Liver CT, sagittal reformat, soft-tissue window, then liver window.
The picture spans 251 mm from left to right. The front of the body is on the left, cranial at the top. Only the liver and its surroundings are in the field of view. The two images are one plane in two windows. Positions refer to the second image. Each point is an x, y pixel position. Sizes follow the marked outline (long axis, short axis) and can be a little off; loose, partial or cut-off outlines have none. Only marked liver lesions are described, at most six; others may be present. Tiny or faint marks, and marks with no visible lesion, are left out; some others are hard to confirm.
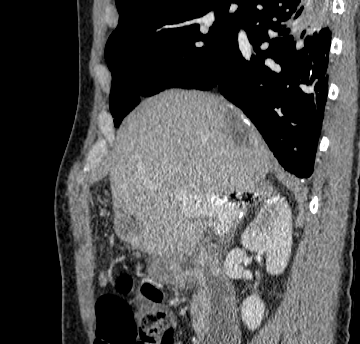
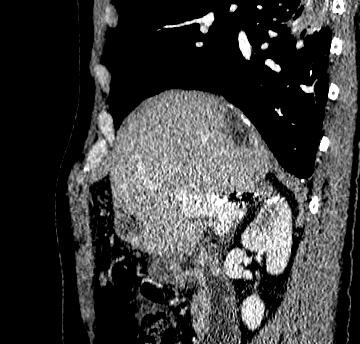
Description: Two marked liver lesions are seen on this plane. (1) 30 by 18 mm ovoid hypoattenuating lesion in the right liver lobe, posteriorly, subcapsular, at (234, 126). (2) 19 by 17 mm round hypoattenuating lesion in the liver, subcapsular, at (128, 225). Lesion 1 measures about 35 HU against about 85 HU in the liver around it.
Impression: Two liver lesions, the largest 3.0 cm on this plane.